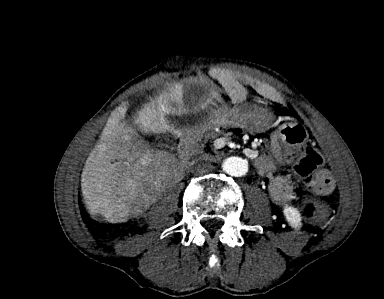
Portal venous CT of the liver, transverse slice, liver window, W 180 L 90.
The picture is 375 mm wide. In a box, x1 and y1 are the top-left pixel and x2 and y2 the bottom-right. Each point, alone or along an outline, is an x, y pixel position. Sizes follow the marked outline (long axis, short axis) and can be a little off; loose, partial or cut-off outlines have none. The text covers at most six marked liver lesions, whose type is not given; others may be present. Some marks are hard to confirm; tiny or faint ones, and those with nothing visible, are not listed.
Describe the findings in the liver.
At least two marked liver lesions are seen on this slice. (1) Heterogeneously enhancing mass, mainly in the left lobe, at (185, 102). It is larger on the slices above. (2) 9 mm hypoattenuating lesion in the right lobe, outline 97,214 100,214 103,217 102,220 98,221 95,219 95,215.
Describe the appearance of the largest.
Lesion 1 enhances only in part, measuring from about 35 to 105 HU.